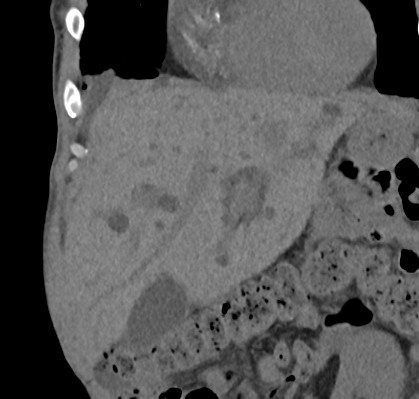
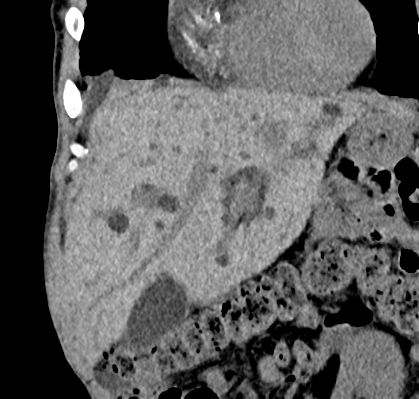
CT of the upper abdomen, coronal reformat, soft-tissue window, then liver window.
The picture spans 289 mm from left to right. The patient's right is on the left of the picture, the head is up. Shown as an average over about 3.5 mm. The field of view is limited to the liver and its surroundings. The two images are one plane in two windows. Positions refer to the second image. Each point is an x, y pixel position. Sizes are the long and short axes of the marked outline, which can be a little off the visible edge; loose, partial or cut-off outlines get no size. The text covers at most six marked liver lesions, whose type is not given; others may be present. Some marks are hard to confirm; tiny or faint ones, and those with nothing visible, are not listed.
- Findings: At least four marked liver lesions are seen on this plane. (1) Hypoattenuating lesion, in the left liver lobe, at (332, 112). (2) Rounded hypoattenuating lesion, 16 by 15 mm, in the right liver lobe, at (118, 222). (3) Hypoattenuating focal lesion in the left hepatic lobe, at (222, 258). (4) Hypoattenuating lesion, 6 mm, in the liver, at (159, 225). Lesion 4 is too small to characterize.
- Appearance: Lesion 1 measures about 15 HU against about 50 HU in the liver around it.
- Impression: Multiple liver lesions in both lobes. All are hypoattenuating to the liver.